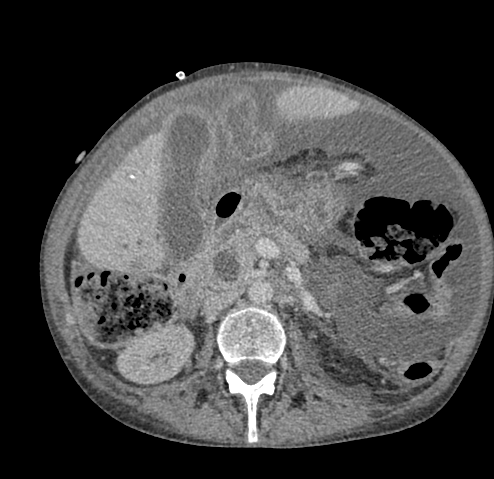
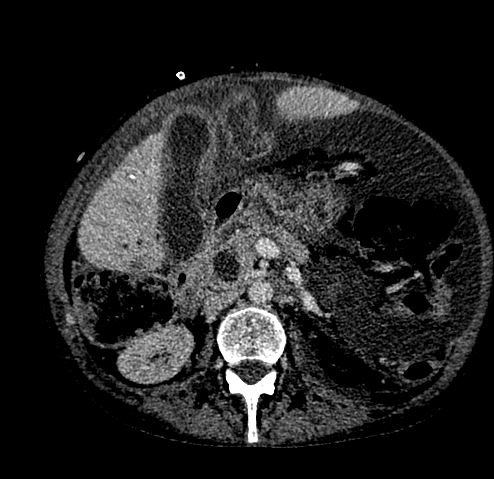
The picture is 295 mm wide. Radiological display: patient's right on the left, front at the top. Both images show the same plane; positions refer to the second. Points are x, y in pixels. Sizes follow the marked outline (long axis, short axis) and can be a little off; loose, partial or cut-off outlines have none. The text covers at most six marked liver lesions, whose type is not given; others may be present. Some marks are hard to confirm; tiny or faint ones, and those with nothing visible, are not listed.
CT abdomen, portal venous phase, axial slice, soft-tissue window, then liver window.
{"findings": "This slice shows a hypoattenuating, poorly enhancing focal lesion in the right liver lobe. This slice passes near its lower end.", "appearance": "It measures about 60 HU against about 95 HU in the liver around it.", "position": "(138, 265).", "impression": "Hypoattenuating, poorly enhancing focal lesion in the right liver lobe."}